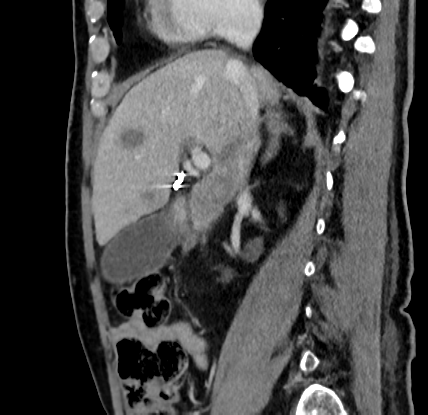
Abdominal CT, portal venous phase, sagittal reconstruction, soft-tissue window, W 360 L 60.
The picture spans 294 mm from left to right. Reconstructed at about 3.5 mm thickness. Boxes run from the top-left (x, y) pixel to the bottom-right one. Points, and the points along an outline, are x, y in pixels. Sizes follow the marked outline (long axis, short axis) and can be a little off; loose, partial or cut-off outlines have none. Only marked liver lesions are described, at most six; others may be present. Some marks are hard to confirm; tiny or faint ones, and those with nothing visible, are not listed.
Three marked liver lesions are seen on this plane. (1) Large lobulated hypoattenuating lesion, in the liver, at (233, 140). (2) Poorly enhancing, hypoattenuating focal lesion, 19 x 18 mm, in the liver, outline 126,125 139,127 145,134 144,142 136,149 124,149 119,143 120,131. (3) Hypoattenuating lesion in the liver, at (151, 197). Lesion 1's attenuation is about 65 HU; the adjacent liver is about 90 HU. It shows heterogeneous contrast enhancement, from about 40 to 90 HU. It could be a cluster of lesions or two adjacent lesions that have merged.